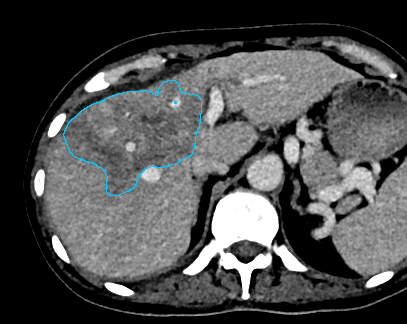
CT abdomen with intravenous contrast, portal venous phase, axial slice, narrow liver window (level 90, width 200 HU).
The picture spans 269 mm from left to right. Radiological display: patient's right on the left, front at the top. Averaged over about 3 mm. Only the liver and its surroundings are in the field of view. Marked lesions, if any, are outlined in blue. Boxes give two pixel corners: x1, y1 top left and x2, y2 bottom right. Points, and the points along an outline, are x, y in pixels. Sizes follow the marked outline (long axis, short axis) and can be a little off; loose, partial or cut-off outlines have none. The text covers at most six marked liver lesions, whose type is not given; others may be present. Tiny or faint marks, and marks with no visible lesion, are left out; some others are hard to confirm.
- Findings: This slice shows a slightly hypoattenuating lesion mostly in the right hepatic lobe, about 93 x 62 mm.
- Appearance: It measures about 75 HU against about 90 HU in the liver around it.
- Impression: Slightly hypoattenuating lesion, 9.3 cm, mostly in the right hepatic lobe.